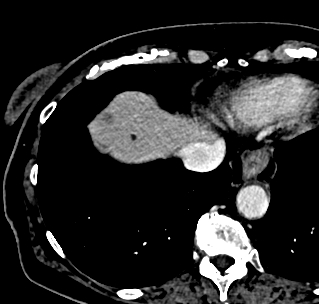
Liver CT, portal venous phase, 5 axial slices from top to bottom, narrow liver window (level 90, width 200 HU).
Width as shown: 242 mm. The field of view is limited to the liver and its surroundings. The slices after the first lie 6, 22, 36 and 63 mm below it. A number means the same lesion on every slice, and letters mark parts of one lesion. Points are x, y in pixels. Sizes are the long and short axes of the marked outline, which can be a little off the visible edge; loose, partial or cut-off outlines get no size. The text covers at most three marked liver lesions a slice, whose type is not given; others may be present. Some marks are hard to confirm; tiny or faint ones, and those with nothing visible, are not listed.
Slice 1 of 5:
(1) This slice shows a hypoattenuating lesion in the right liver lobe, about 0.5 cm. At this size it is too small to characterize. Position: (133, 137).
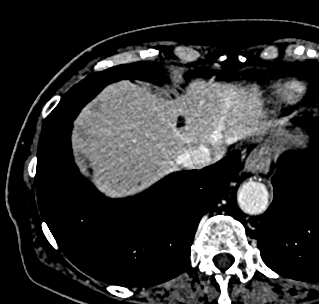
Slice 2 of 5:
(2) This slice shows a hypoattenuating lesion in the liver, about 1.0 x 0.7 cm. It measures about -5 HU against about 110 HU in the liver around it. It is well defined. Position: (180, 123).
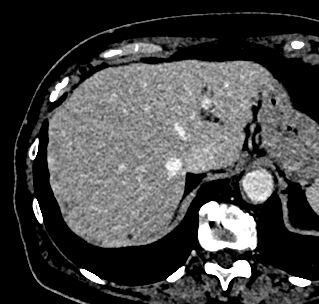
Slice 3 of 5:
(3) This slice shows a hypoattenuating lesion in the right liver lobe, posteriorly, about 0.4 cm. It is too small to characterize. Location on the image: (129, 236).
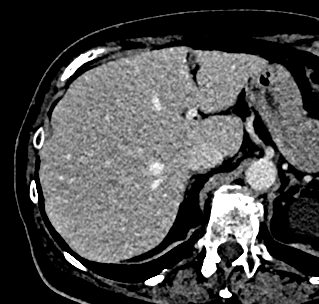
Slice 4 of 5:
No focal liver lesion is marked on this slice. The liver measures about 100 HU.
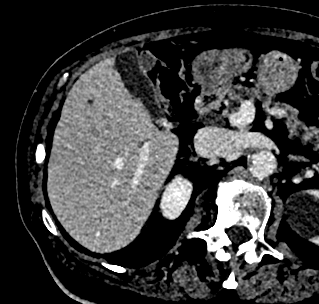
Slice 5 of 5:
(4) Hypoattenuating focal lesion in the right lobe, anteriorly, about 0.6 cm. It is too small to characterize. It lies at (90, 101).
Summary: The scan holds four marked liver lesions. The largest spans 8 mm transverse, 9 mm anteroposterior and 10 mm craniocaudal, volume about 0.35 mL.